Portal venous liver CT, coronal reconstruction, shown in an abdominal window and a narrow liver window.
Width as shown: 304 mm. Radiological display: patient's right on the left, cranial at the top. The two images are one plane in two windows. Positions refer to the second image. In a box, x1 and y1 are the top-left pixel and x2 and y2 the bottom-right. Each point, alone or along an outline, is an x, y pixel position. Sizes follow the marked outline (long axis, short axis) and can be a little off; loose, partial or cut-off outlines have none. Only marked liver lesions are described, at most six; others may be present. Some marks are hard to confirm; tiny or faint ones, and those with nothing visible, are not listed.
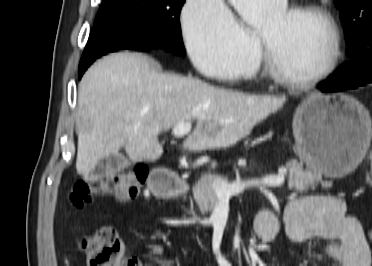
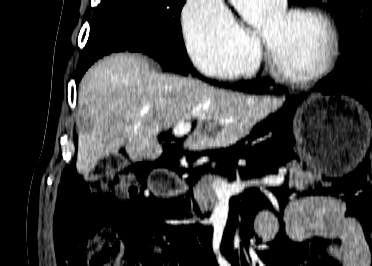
Description: Two focal liver lesions are marked on this plane. (1) Hypoattenuating lesion, in the right liver lobe, at (85, 123). Only its margin lies in this plane. (2) 16 by 14 mm hypoattenuating lesion in the liver, within x1=203 y1=119 x2=219 y2=137. Lesion 1 measures about 85 HU against about 115 HU in the liver around it.
Impression: Two liver lesions on this plane.